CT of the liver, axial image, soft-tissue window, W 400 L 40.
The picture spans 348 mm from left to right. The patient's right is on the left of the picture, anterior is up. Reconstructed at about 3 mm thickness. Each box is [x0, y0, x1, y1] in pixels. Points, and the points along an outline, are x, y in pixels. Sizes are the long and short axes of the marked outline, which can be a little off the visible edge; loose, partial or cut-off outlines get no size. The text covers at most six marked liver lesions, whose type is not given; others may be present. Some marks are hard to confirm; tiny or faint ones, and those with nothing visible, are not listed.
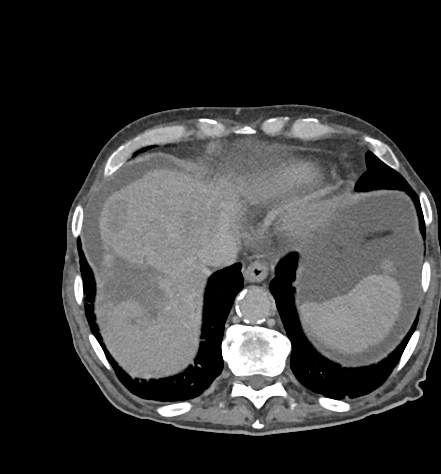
- Findings: This slice shows at least two marked liver lesions. (1) 104 by 71 mm heterogeneous lesion in the right liver lobe, subcapsular, outline 113,256 120,257 133,264 145,265 153,268 159,276 173,283 184,298 189,322 190,345 184,360 169,373 159,376 144,376 133,372 118,359 103,336 99,325 99,310 105,297 102,293 101,276 106,268 106,258. (2) 26 by 19 mm oval hypoattenuating focal lesion in the right lobe, outline 113,200 122,200 127,207 125,223 123,227 118,231 110,230 104,222 104,211 107,205.
- Impression: Multiple liver lesions in the right lobe, up to 10.4 cm here.